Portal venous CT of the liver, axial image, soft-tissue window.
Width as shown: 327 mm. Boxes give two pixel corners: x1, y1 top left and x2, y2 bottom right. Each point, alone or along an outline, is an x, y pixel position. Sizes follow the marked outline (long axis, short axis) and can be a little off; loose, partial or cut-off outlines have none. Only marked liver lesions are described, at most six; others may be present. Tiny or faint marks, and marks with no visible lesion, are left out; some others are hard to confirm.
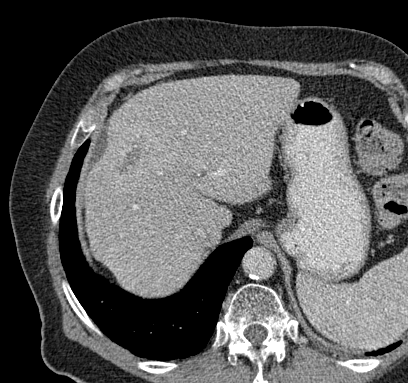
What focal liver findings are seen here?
Hypoattenuating, poorly enhancing lesion mostly in the right hepatic lobe, about 29 by 12 mm.
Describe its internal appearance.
It measures about 55 HU against about 100 HU in the liver around it.
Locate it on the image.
Its outline runs through 139,143 142,145 143,148 136,165 125,172 121,173 119,172 116,169 118,163 127,152 130,151.